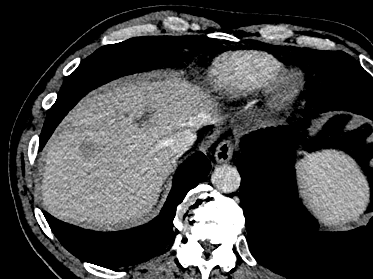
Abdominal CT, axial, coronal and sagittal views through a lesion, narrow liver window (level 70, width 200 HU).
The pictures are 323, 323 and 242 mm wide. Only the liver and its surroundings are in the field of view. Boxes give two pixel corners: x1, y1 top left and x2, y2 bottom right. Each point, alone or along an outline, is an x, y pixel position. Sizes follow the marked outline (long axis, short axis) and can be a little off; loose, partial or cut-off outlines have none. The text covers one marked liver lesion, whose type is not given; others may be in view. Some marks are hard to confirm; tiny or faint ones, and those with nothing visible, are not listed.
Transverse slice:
A hypoattenuating lesion is seen in the liver; it measures about 2.0 x 1.2 cm on this slice. It measures about 45 HU against about 85 HU in the liver around it. Its outline runs through 147,110 150,110 153,112 150,123 146,126 138,127 133,122 134,117.
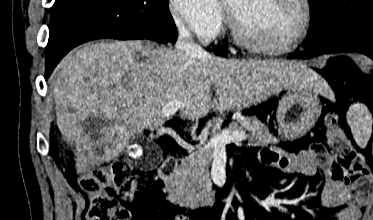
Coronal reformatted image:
Position: (144, 56).
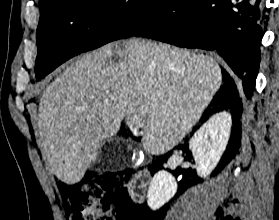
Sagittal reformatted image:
1.9 x 1.3 cm. Outline: 119,43 122,45 121,52 124,55 125,60 118,62 117,64 114,64 110,60 110,58 114,52 114,47.
IMPRESSION: Hypoattenuating lesion in the liver.